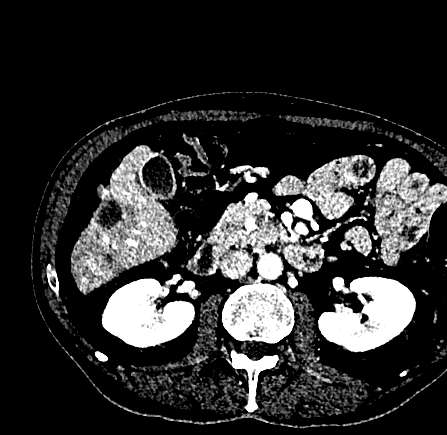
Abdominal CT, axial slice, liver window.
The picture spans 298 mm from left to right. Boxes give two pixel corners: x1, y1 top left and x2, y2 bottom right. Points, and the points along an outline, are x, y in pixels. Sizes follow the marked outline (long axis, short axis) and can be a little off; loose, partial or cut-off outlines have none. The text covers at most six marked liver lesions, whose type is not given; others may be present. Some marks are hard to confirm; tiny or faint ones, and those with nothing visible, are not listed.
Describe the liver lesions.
A round hypoattenuating lesion is seen in the right lobe; it measures about 20 x 17 mm on this slice.
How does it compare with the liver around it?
It is hypoattenuating to the liver parenchyma by about 95 HU (40 versus 135 HU).
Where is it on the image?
It lies within x1=97 y1=198 x2=123 y2=227.